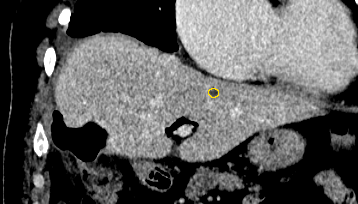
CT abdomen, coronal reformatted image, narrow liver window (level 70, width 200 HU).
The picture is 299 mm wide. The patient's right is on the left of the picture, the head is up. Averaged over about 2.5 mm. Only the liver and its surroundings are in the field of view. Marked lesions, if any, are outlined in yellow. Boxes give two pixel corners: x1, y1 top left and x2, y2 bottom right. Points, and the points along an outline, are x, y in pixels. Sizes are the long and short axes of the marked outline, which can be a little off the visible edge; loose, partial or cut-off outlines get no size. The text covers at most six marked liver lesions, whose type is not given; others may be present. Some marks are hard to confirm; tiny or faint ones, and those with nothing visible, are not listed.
This plane shows a hypoattenuating focal lesion in the left hepatic lobe, about 8 mm. It is too small to characterize.